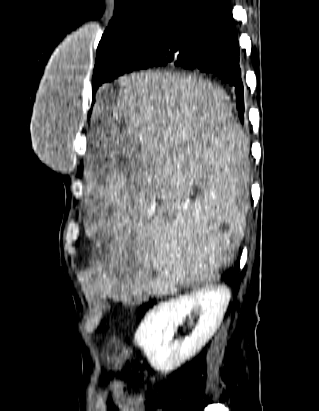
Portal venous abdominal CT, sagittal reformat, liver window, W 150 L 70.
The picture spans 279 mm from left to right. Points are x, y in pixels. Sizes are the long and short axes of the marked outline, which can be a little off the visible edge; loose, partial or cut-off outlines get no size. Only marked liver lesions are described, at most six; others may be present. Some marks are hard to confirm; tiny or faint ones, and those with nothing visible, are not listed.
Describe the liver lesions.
This plane shows at least five marked areas, which belong to at least four liver lesions. (1a) Large faintly hypoattenuating part, in the right hepatic lobe, at (119, 167). (2) 23 x 14 mm hypoattenuating, poorly enhancing lesion in the right hepatic lobe, subcapsular, at (108, 94). (3) 15 x 9 mm hypoattenuating, poorly enhancing lesion in the right liver lobe, at (197, 190). (1b) Hypoattenuating part, in the right hepatic lobe, at (167, 214). (4) 9 mm hypoattenuating lesion in the right lobe, at (224, 227). Lesion 4 is too small to characterize.
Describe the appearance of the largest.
Part 1a's attenuation is about 70 HU; the adjacent liver is about 85 HU. It could be a cluster of lesions or two adjacent lesions that have merged.